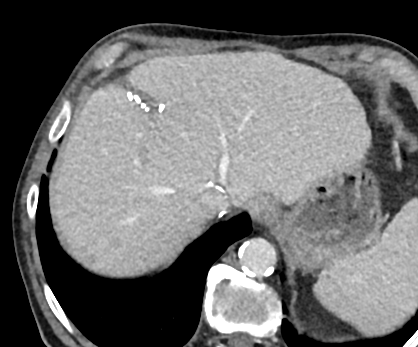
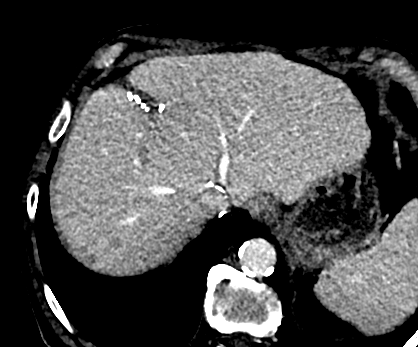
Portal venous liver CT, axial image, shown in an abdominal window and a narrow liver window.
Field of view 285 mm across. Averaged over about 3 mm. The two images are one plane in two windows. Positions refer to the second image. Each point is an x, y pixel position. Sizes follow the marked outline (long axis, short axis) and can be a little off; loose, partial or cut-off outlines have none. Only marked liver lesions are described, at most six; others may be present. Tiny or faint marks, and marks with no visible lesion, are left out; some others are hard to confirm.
- Findings: A hypoattenuating lesion is seen in the right hepatic lobe, toward the back; it measures about 4 mm on this slice. At this size it is too small to characterize.
- Position: It lies at (92, 259).
- Impression: Hypoattenuating lesion in the right hepatic lobe, up to 4 mm here.